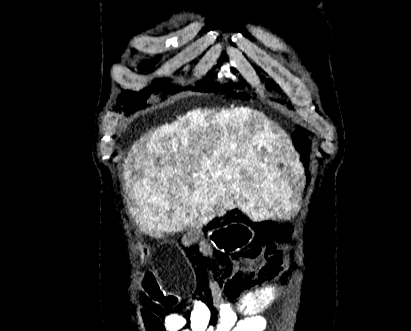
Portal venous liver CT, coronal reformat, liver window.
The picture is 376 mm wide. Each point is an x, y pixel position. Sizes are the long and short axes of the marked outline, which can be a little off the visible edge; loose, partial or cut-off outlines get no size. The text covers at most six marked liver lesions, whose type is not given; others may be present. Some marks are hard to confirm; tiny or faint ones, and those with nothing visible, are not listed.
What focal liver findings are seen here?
This plane shows at least six marked areas, which belong to at least three liver lesions. (1a) Large part with heterogeneous enhancement, in the left hepatic lobe, at (201, 140). (1b) Rounded hypoattenuating part, 11 by 10 mm, in the liver, at (138, 174). (1c) Hypoattenuating part in the left liver lobe, at (275, 129). (1d) Hypoattenuating part, in the left liver lobe, at (168, 139). (2) Hypoattenuating lesion, 6 mm, in the left liver lobe, at (280, 165). (3) Hypoattenuating lesion in the left hepatic lobe, at (188, 214). At this size, lesion 2 is too small to characterize.
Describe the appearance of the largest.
Part 1a's outline is notched, as when neighboring lesions touch.